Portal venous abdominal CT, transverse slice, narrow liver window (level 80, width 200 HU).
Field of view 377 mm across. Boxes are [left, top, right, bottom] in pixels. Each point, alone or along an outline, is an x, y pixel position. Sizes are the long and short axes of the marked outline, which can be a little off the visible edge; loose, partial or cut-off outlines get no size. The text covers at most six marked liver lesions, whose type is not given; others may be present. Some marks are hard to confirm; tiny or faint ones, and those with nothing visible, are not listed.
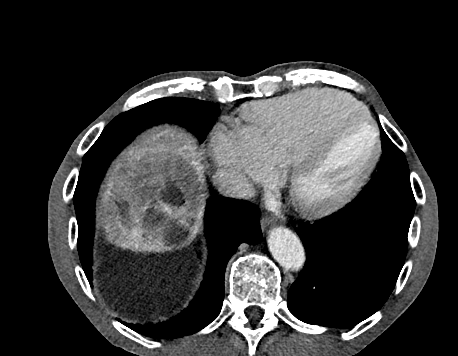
{"findings": "A faintly hypoattenuating lesion is seen mostly in the right hepatic lobe; it measures about 93 by 80 mm on this slice.", "appearance": "Its attenuation is about 65 HU; the adjacent liver is about 80 HU. It enhances only in part, measuring from about 25 to 100 HU.", "position": "[102, 153, 201, 248].", "impression": "Faintly hypoattenuating lesion mostly in the right hepatic lobe, 9.3 cm on this slice."}